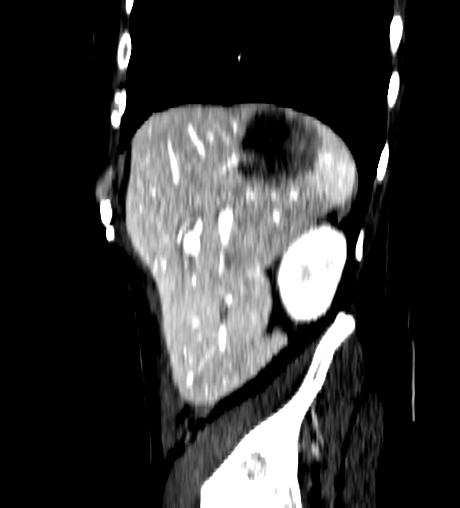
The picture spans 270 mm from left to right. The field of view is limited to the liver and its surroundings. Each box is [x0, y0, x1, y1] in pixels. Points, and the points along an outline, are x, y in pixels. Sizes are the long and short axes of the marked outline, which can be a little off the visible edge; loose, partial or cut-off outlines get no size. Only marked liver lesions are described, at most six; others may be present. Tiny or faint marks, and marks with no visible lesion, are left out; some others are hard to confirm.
CT abdomen, sagittal reformat, liver window.
Findings: This plane shows a rounded hypoattenuating mass lesion in the right hepatic lobe, about 5.2 x 4.7 cm. Its attenuation is about 50 HU; the adjacent liver is about 135 HU. It is heterogeneous. It lies within [238, 107, 317, 187].
Summary: Rounded hypoattenuating mass lesion, 5.2 cm, in the right hepatic lobe.